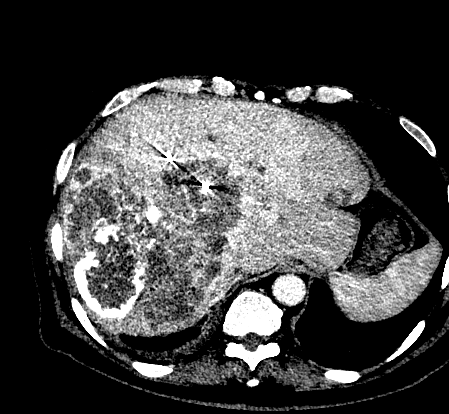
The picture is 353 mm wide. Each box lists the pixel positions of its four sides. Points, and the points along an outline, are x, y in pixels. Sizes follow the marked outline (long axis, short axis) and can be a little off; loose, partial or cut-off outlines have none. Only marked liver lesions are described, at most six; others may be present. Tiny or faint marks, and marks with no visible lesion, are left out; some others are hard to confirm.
CT of the liver, portal venous phase, transverse slice, liver window.
Findings: Two marked liver lesions are seen on this slice. (1) Lobulated heterogeneous mass lesion mostly in the right hepatic lobe, 154 x 141 mm overall, within left=67, top=158, right=240, bottom=332. (2) Hypoattenuating lesion in the left liver lobe, at (338, 198). Lesion 1 could be a cluster of lesions or two adjacent lesions that have merged. A markedly hyperattenuating focus of over 500 HU lies within it at (79, 275).
IMPRESSION: Two liver lesions in both lobes, the largest 15.4 cm on this slice.